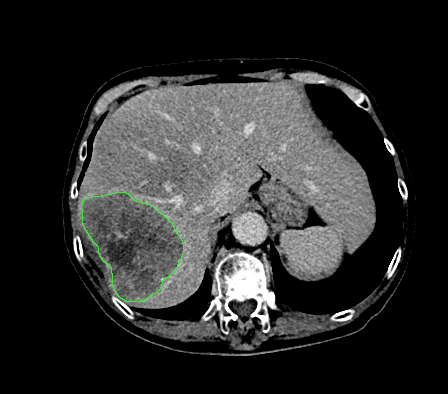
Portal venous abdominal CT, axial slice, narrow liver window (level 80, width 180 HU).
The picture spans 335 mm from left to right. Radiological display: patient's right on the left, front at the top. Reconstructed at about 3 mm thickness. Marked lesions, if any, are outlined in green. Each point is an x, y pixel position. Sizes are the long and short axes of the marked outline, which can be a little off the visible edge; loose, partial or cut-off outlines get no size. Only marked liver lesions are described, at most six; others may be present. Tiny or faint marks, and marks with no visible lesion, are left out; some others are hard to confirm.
Description: There is an ovoid hypoattenuating, poorly enhancing mass lesion in the right lobe, measuring about 87 by 62 mm. It is hypoattenuating to the liver parenchyma by about 30 HU (55 versus 85 HU).
Impression: Ovoid hypoattenuating, poorly enhancing mass lesion, 8.7 cm, in the right lobe.